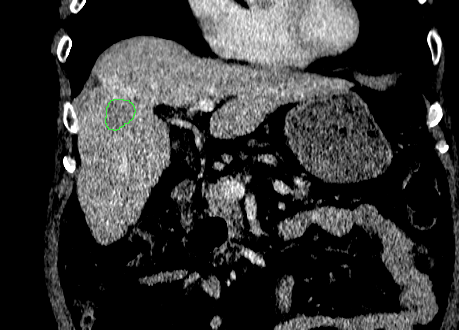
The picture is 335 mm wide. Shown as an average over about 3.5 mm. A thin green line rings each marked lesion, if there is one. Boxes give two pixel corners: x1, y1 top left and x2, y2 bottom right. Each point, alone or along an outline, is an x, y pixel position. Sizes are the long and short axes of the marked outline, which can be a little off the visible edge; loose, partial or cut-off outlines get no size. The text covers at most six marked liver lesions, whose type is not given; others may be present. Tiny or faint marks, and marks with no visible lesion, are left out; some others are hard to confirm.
CT of the upper abdomen, coronal reconstruction, liver window.
On this image: There is a hypoattenuating focal lesion in the right liver lobe, measuring about 24 by 20 mm. It measures about 65 HU against about 85 HU in the liver around it.
IMPRESSION: Hypoattenuating focal lesion in the right liver lobe, up to 2.4 cm here.